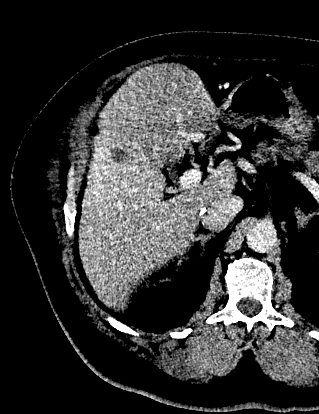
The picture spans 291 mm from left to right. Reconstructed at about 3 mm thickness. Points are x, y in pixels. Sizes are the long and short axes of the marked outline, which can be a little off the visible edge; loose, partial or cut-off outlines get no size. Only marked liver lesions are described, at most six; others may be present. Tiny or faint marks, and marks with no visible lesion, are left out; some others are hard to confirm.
CT of the upper abdomen, axial slice, liver window.
This slice shows a hypoattenuating focal lesion in the right lobe. This slice passes near its lower end. Its attenuation is about 40 HU; the adjacent liver is about 85 HU. Position: (119, 154).